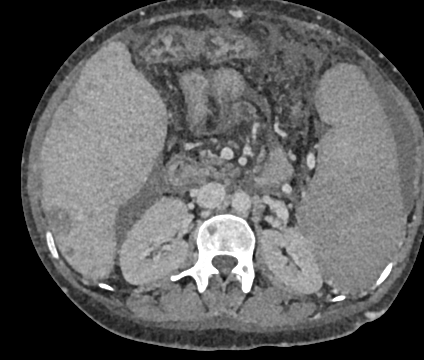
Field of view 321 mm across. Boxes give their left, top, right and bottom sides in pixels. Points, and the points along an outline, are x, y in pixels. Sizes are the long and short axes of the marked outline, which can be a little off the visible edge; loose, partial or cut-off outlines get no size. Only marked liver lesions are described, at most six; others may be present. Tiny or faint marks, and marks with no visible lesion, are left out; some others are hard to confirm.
CT of the upper abdomen, portal venous phase, axial slice, abdominal window (level 50, width 400 HU).
On this image: Four marked liver lesions are seen on this slice. (1) 23 by 19 mm rounded poorly enhancing, hypoattenuating focal lesion in the right liver lobe, outline (56, 207) (67, 209) (71, 212) (73, 216) (73, 226) (66, 234) (55, 232) (48, 222) (47, 212). (2) Hypoattenuating focal lesion in the right hepatic lobe, toward the front, at (67, 108). (3) Hypoattenuating focal lesion, 7 mm, in the right hepatic lobe, posteriorly, within left=66, top=248, right=73, bottom=255. (4) Hypoattenuating lesion, 6 mm, in the right lobe, toward the front, outline (90, 83) (94, 86) (91, 89) (87, 88) (87, 85). Lesion 3 is too small to characterize. Lesion 1's attenuation is about 55 HU; the adjacent liver is about 95 HU.
IMPRESSION: Four liver lesions in the right lobe on this slice. All are hypoattenuating to the liver.